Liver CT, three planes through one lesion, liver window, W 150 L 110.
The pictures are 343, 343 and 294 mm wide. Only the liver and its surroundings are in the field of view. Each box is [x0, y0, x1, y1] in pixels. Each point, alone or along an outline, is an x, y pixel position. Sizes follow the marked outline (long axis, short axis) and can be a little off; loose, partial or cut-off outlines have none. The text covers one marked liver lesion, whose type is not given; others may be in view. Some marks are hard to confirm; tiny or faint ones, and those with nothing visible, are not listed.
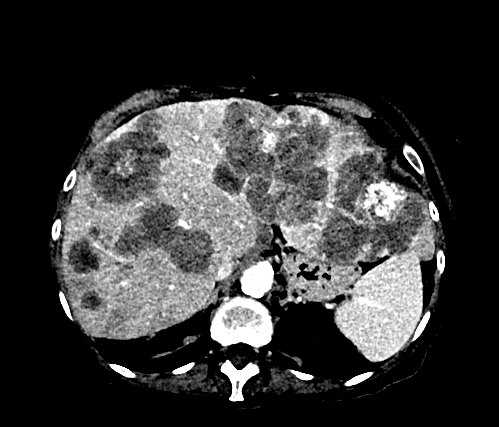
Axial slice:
Hypoattenuating focal lesion in the right lobe, about 2.4 x 2.2 cm. It measures about 65 HU against about 125 HU in the liver around it. Its bounding box is [67, 239, 98, 273].
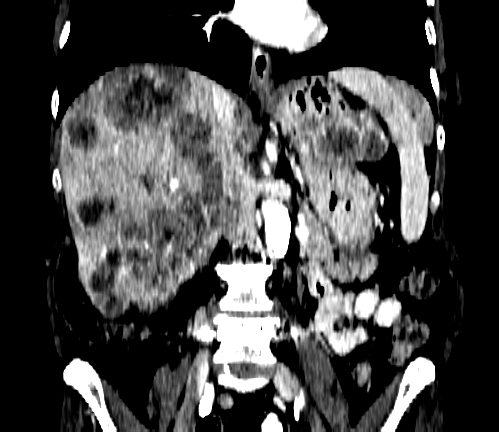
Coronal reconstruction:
2.6 x 2.1 cm. It lies within [66, 118, 98, 152].
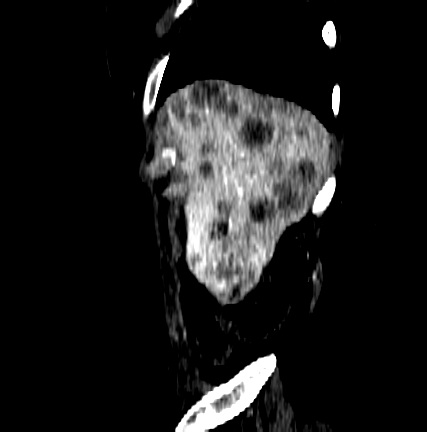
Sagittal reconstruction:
2.5 x 2.3 cm. Its bounding box is [240, 118, 273, 152].
Conclusion: The lesion has a longest axial diameter of 24 mm over all slices, spans 24 mm from top to bottom and holds about 6.6 mL.